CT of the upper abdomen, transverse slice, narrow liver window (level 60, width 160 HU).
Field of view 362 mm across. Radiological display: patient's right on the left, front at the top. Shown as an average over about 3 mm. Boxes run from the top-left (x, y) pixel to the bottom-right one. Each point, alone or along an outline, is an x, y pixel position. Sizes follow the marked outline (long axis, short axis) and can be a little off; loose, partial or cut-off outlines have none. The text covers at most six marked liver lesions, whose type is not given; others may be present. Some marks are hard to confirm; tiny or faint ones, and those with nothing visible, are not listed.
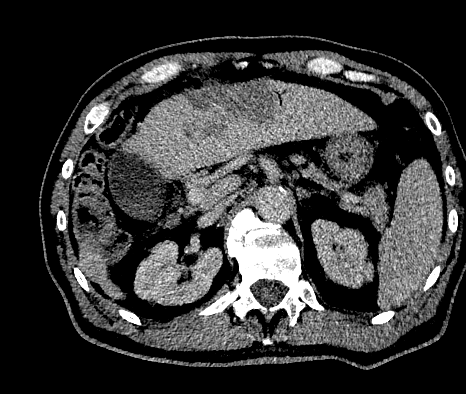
This slice shows two marked areas that join into one lesion outside it. (1a) Lobulated hypoattenuating part mostly in the left hepatic lobe, subcapsular, 71 by 44 mm overall, within (186, 78) to (276, 136). (1b) Hypoattenuating part, 7 mm, in the liver, within (185, 129) to (193, 136). Part 1a's attenuation is about 45 HU; the adjacent liver is about 70 HU. It may consist of adjoining lesions.